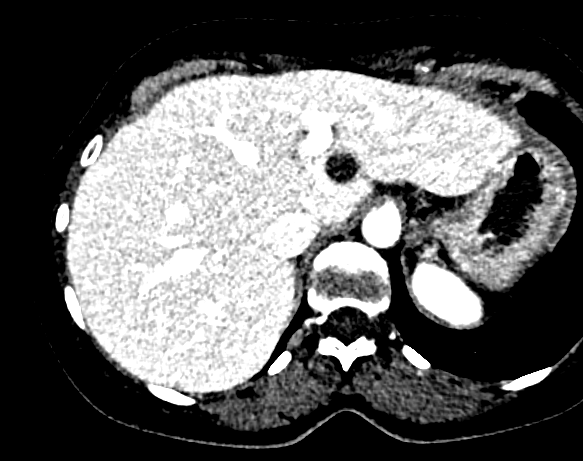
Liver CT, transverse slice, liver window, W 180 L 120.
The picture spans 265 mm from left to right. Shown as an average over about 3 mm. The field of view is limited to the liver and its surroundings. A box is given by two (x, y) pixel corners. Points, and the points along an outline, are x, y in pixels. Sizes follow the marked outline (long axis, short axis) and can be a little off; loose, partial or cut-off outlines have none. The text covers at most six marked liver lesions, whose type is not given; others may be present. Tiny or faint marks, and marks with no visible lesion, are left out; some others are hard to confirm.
- Findings: This slice shows a round hypoattenuating lesion in the liver, about 1.5 x 1.4 cm.
- Appearance: Its attenuation is about 40 HU; the adjacent liver is about 200 HU. It is well defined.
- Position: (326, 152)-(358, 182).
- Impression: Round hypoattenuating lesion, 1.5 cm, in the liver.